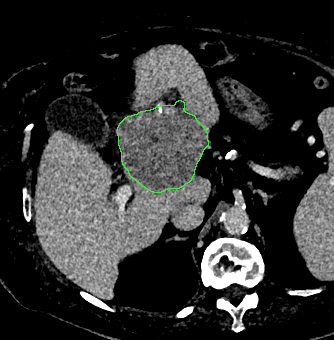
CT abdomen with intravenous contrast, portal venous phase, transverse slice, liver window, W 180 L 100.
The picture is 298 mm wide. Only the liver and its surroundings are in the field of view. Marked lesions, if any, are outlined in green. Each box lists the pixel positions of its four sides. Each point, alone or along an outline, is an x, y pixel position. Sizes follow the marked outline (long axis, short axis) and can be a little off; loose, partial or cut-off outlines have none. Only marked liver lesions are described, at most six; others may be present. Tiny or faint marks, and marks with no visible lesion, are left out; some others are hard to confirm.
- Findings: This slice shows a round hypoattenuating lesion in the liver, about 84 by 78 mm.
- Appearance: Its attenuation is about 80 HU; the adjacent liver is about 100 HU.
- Impression: Round hypoattenuating lesion in the liver, 8.4 cm on this slice.